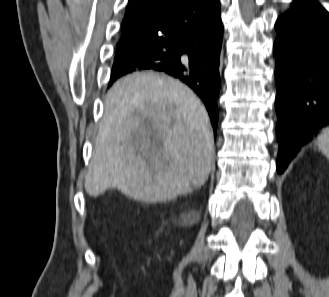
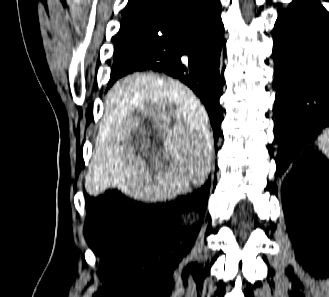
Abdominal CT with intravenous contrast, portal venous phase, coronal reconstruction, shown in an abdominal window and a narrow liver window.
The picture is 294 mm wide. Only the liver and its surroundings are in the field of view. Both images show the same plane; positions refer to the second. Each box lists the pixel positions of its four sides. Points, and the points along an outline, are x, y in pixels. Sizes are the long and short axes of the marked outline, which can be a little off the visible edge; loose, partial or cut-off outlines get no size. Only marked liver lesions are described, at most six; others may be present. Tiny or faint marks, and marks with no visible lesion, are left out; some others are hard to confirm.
A hypoattenuating mass lesion is seen in the right liver lobe, abutting the liver capsule; it measures about 9.4 x 8.1 cm on this plane. It is hypoattenuating to the liver parenchyma by about 25 HU (75 versus 100 HU). It is partially enhancing, ranging from about 35 to 95 HU. Its bounding box is left=121, top=98, right=212, bottom=196.